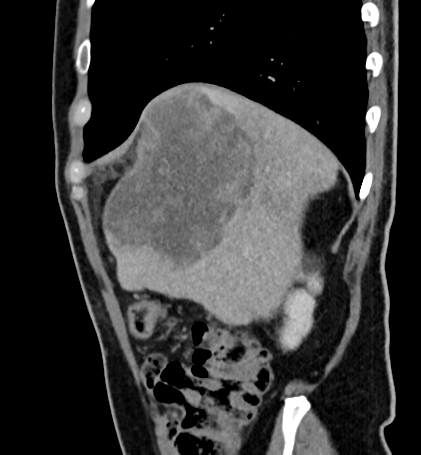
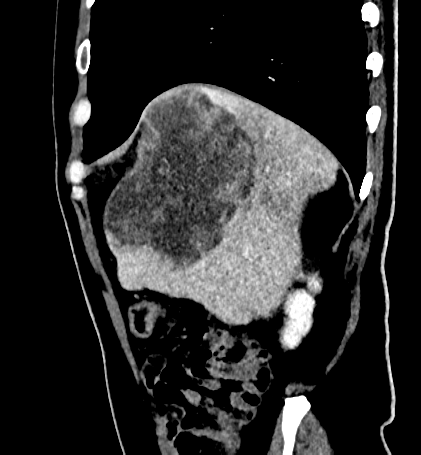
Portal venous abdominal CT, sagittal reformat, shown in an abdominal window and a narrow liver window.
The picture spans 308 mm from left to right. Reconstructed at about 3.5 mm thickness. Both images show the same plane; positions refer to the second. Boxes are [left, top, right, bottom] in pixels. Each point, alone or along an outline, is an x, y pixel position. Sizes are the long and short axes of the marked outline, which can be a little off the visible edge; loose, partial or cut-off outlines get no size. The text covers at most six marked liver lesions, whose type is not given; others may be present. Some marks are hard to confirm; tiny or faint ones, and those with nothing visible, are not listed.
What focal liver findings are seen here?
Hypoattenuating lesion in the right lobe, abutting the liver capsule, about 136 by 92 mm.
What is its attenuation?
It is hypoattenuating to the liver parenchyma by about 50 HU (40 versus 90 HU). It is partially enhancing, ranging from about 20 to 75 HU.
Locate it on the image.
Outline: 170,86 206,90 208,98 221,105 221,113 232,116 253,142 255,156 254,185 224,226 221,240 181,270 172,270 150,245 117,247 111,229 114,194 126,180 126,172 142,165 138,148 145,101 170,93.